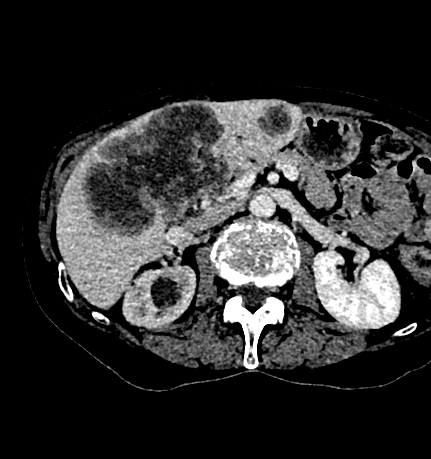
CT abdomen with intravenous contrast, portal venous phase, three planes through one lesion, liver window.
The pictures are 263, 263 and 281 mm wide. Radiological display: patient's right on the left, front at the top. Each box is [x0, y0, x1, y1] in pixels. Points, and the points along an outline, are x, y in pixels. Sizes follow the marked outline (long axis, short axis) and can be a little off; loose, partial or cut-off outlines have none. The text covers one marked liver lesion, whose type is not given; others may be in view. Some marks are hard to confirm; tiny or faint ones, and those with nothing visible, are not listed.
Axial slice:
A hypoattenuating lesion is seen mainly in the right lobe; it measures about 97 by 70 mm on this slice. Its attenuation is about 35 HU; the adjacent liver is about 100 HU. It is partially enhancing, ranging from about 15 to 70 HU. Its outline runs through 183,105 202,105 213,113 221,129 212,151 227,167 226,183 210,193 201,210 188,219 170,220 157,213 146,228 133,234 104,227 96,220 84,188 88,170 102,159 101,148 109,140 136,130 157,112.
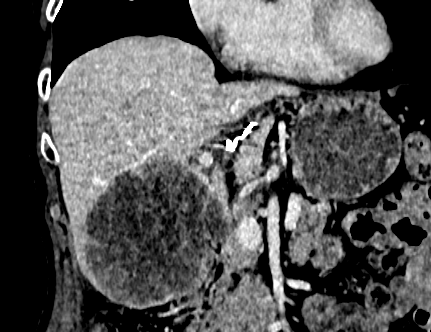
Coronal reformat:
Position: (145, 234).
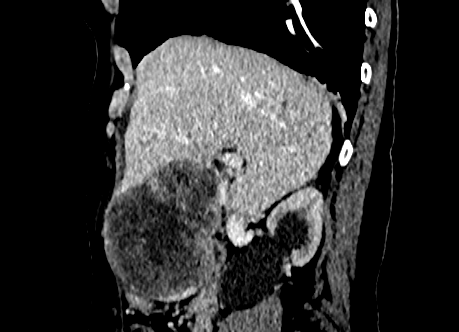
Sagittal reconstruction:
92 by 70 mm. Outline: 174,160 207,165 219,180 220,220 197,249 198,255 209,255 208,277 195,285 190,298 138,298 137,290 116,277 109,261 109,209 130,186 150,180 157,168.
IMPRESSION: Hypoattenuating lesion mainly in the right lobe.